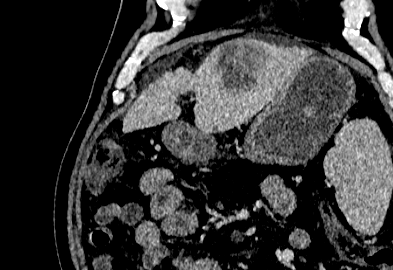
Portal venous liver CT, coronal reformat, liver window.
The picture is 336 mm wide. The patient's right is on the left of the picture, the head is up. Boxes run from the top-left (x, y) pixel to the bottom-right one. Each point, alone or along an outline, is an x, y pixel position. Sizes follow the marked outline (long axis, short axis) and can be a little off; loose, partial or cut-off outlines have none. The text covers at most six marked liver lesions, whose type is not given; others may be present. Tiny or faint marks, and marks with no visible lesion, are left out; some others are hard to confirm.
On this image: Round poorly enhancing, hypoattenuating mass lesion in the left hepatic lobe, about 49 by 45 mm. It is hypoattenuating to the liver parenchyma by about 40 HU (40 versus 80 HU). Position: (214, 40) to (268, 91).
Conclusion: Round poorly enhancing, hypoattenuating mass lesion in the left hepatic lobe, 4.9 cm on this plane.